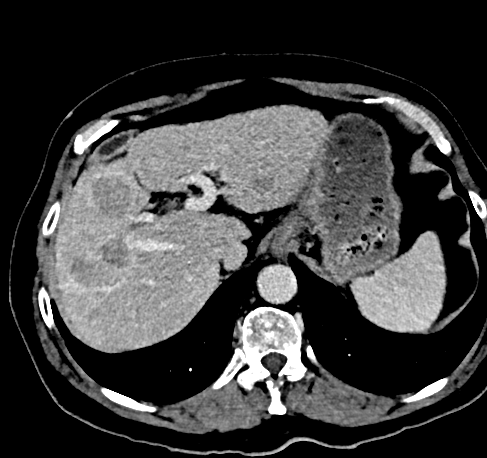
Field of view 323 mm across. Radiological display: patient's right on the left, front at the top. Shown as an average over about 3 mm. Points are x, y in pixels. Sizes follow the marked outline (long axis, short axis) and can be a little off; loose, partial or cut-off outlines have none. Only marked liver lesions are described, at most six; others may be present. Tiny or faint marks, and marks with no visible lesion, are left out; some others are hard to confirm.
Liver CT with intravenous contrast, portal venous phase, axial slice, liver window, W 200 L 70.
Description: Four marked liver lesions are seen on this slice. (1) 30 by 26 mm rounded hypoattenuating lesion in the right hepatic lobe, at (112, 197). (2) 18 by 17 mm round hypoattenuating focal lesion in the right liver lobe, at (115, 252). (3) 12 by 10 mm rounded hypoattenuating focal lesion in the left hepatic lobe, at (261, 184). (4) Hypoattenuating lesion in the right lobe, at (80, 266). It is larger on the slices above. Lesion 1 is hypoattenuating to the liver parenchyma by about 20 HU (80 versus 100 HU).
IMPRESSION: Four liver lesions in both lobes, the largest 3.0 cm on this slice. All are hypoattenuating to the liver.